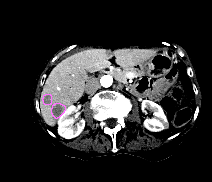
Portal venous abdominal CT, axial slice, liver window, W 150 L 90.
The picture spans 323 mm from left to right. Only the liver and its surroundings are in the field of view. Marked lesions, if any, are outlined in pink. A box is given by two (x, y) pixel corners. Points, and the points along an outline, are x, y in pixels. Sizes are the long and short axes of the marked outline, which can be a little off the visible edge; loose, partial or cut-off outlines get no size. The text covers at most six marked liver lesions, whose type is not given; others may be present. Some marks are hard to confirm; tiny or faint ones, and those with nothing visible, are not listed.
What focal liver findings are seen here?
This slice shows two marked liver lesions. (1) 2.1 x 1.8 cm hypoattenuating focal lesion in the right hepatic lobe, at (58, 109). (2) 1.4 x 1.3 cm hypoattenuating lesion in the right lobe, at (47, 99).
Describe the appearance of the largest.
Lesion 1 measures about 80 HU against about 115 HU in the liver around it.